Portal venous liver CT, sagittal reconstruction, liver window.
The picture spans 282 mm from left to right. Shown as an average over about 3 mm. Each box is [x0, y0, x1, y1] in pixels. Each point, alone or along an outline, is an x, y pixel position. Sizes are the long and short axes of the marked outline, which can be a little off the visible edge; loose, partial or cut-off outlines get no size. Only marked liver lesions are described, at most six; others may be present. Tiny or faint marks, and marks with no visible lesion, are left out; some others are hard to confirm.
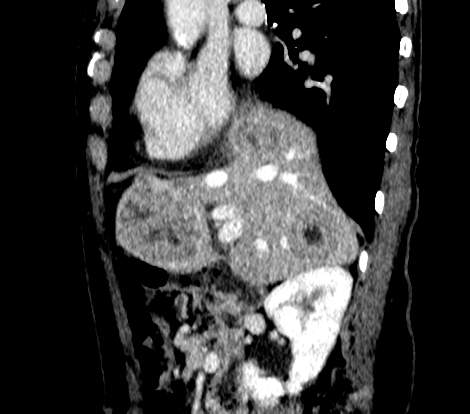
On this image: At least two marked liver lesions are seen on this plane. (1) 58 x 44 mm oval lesion with heterogeneous enhancement in the liver, outline 141,177 151,178 159,187 173,190 179,195 192,213 198,236 194,254 187,261 182,261 181,263 162,263 161,261 153,261 144,254 131,249 119,236 118,212 120,205 129,190. (2) Hypoattenuating lesion in the right liver lobe, at (311, 240).
IMPRESSION: Multiple liver lesions.